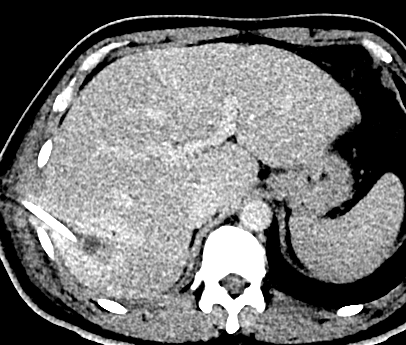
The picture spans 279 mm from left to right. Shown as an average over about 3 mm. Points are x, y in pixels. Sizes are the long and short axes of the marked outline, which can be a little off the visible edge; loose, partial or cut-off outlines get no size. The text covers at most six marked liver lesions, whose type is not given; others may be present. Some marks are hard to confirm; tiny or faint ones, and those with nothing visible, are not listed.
CT abdomen, axial image, narrow liver window (level 50, width 150 HU).
- Findings: Hypoattenuating lesion in the right hepatic lobe, posteriorly. It is larger on the slices below.
- Appearance: It measures about 35 HU against about 85 HU in the liver around it.
- Position: It lies at (95, 244).
- Impression: Hypoattenuating lesion in the right hepatic lobe.